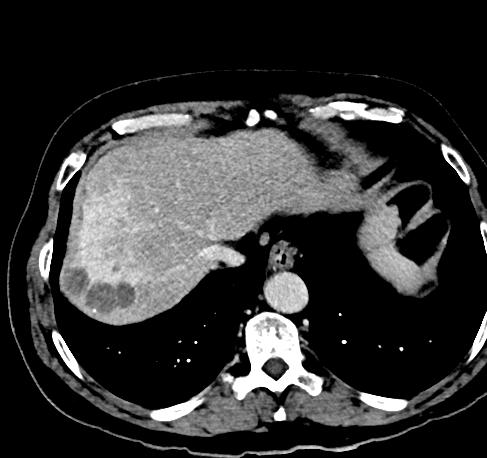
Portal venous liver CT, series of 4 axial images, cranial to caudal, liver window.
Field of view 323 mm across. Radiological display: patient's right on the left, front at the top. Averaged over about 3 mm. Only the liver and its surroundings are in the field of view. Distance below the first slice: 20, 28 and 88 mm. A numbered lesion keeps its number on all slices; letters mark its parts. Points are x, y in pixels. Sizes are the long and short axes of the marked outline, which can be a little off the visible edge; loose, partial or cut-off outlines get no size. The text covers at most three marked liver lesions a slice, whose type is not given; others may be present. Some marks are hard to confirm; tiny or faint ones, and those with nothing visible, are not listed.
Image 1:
(1) There is a hypoattenuating, poorly enhancing lesion in the right lobe, toward the back, measuring about 50 x 20 mm overall. Its attenuation is about 55 HU; the adjacent liver is about 105 HU. Its outline is notched, as when neighboring lesions touch.
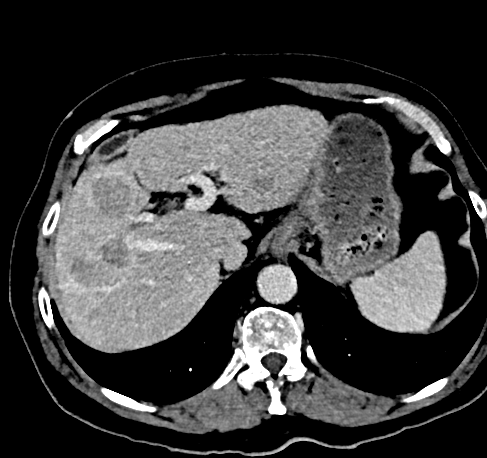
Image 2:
Four marked liver lesions are seen on this slice. (2) 30 x 26 mm rounded hypoattenuating lesion in the right liver lobe, at (112, 197). (3) Hypoattenuating focal lesion, 18 x 17 mm, in the right liver lobe, at (115, 252). (4) Rounded hypoattenuating lesion, 12 x 10 mm, in the left hepatic lobe, at (261, 184). Lesion 2 measures about 80 HU against about 100 HU in the liver around it.
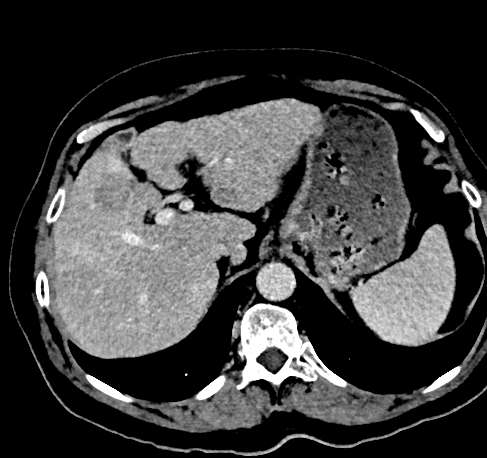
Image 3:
(2) This slice shows a round hypoattenuating focal lesion in the right lobe, about 29 x 25 mm. It is hypoattenuating to the liver parenchyma by about 20 HU (80 versus 100 HU).
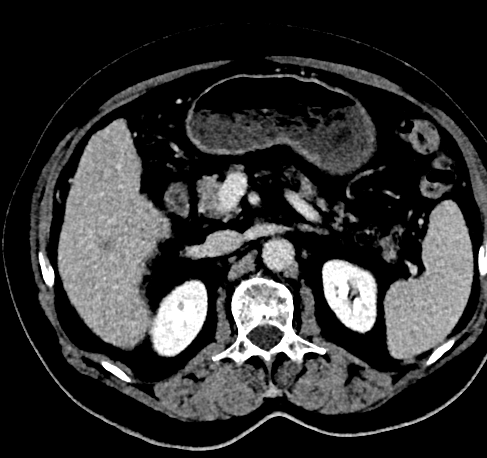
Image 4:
(5) There is a hypoattenuating focal lesion in the right liver lobe. This slice passes near its upper end. Position: (106, 245).
Impression: These slices show five marked liver lesions in both lobes. The largest has a longest axial diameter of 53 mm over all slices, spans 34 mm from top to bottom and holds about 16 mL.